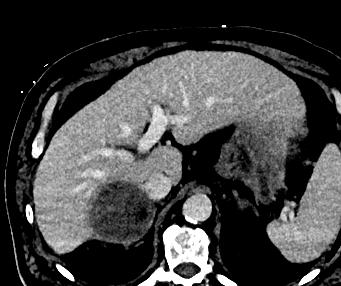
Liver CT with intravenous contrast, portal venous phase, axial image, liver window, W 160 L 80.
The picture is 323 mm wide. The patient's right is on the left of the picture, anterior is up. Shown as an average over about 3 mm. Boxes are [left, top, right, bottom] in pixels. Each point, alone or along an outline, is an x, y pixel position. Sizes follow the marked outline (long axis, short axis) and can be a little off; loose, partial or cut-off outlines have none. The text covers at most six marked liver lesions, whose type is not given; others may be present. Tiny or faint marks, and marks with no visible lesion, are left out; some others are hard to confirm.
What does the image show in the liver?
Poorly enhancing, hypoattenuating mass mostly in the right hepatic lobe, about 63 x 59 mm.
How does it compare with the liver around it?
It measures about 35 HU against about 90 HU in the liver around it.
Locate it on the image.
Position: [88, 181, 152, 242].